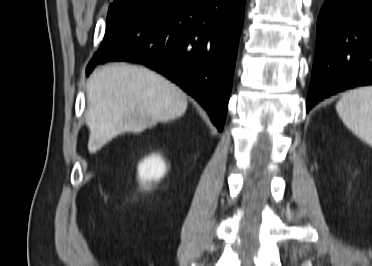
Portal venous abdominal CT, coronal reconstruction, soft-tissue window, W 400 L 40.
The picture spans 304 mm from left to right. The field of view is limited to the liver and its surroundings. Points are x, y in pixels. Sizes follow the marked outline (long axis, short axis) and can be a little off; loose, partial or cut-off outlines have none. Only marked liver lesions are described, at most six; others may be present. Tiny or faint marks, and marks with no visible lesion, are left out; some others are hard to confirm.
A hypoattenuating lesion is seen in the right hepatic lobe; it measures about 26 x 16 mm on this plane. Its attenuation is about 80 HU; the adjacent liver is about 110 HU.